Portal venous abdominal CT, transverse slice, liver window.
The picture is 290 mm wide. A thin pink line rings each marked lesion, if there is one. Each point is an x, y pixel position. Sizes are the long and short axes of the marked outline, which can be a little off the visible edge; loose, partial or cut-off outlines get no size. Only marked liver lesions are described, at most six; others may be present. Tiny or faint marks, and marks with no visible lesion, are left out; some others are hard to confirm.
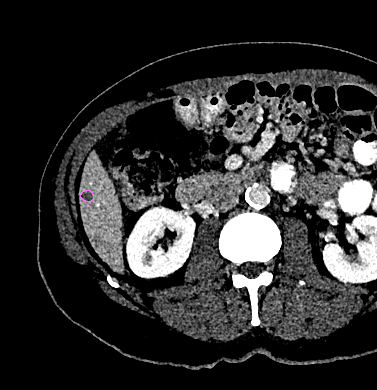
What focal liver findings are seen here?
There is a hypoattenuating lesion in the right hepatic lobe, measuring about 9 mm.